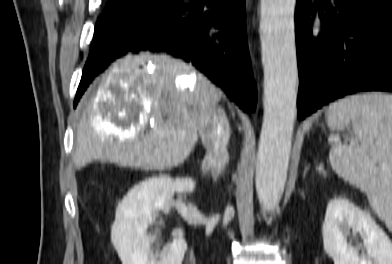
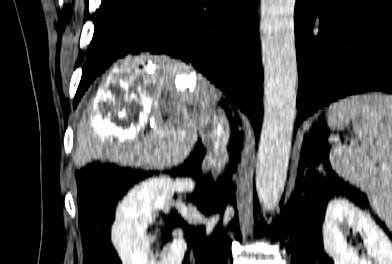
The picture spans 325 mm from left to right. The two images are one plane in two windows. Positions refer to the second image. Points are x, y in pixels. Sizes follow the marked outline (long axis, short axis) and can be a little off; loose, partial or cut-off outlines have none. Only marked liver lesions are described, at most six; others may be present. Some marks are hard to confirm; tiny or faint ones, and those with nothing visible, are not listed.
CT abdomen, portal venous phase, coronal reconstruction, soft-tissue window, then liver window.
There is a large heterogeneous mass in the right liver lobe, subcapsular. A markedly hyperattenuating focus of over 1000 HU lies within it. Position: (131, 100).